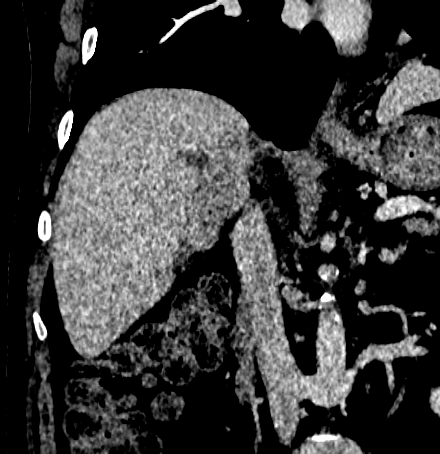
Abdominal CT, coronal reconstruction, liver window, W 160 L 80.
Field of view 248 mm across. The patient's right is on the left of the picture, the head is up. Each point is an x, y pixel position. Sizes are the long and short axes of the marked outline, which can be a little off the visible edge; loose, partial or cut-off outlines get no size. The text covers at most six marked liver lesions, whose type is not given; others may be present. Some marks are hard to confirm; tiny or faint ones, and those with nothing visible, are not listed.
This plane shows a large hypoattenuating lesion mostly in the right hepatic lobe. It is hypoattenuating to the liver parenchyma by about 20 HU (70 versus 90 HU). Its attenuation is heterogeneous, from about 40 to 95 HU. It may consist of adjoining lesions. Position: (212, 200).